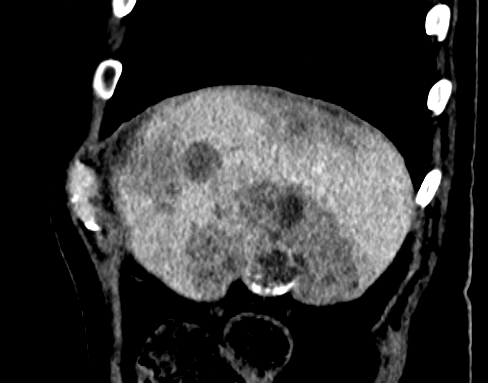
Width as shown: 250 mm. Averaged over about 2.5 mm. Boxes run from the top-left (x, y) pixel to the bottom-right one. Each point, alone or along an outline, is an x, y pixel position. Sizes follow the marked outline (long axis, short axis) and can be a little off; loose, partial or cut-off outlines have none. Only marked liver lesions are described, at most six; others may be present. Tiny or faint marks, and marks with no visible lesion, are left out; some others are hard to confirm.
Portal venous liver CT, sagittal reconstruction, liver window.
This plane shows at least two marked liver lesions. (1) Large hypoattenuating lesion in the right hepatic lobe, subcapsular, at (267, 231). (2) Hypoattenuating lesion, in the right hepatic lobe, at (293, 122). This plane passes near its edge. Lesion 1 is hypoattenuating to the liver parenchyma by about 35 HU (70 versus 105 HU). It is partially enhancing, ranging from about 30 to 95 HU. It may consist of adjoining lesions.